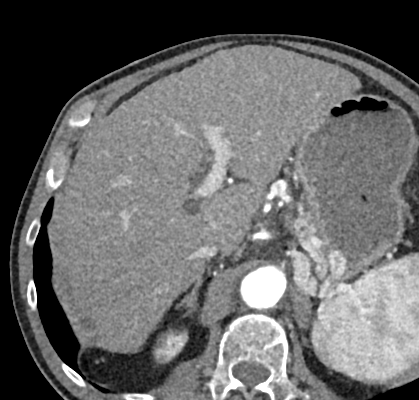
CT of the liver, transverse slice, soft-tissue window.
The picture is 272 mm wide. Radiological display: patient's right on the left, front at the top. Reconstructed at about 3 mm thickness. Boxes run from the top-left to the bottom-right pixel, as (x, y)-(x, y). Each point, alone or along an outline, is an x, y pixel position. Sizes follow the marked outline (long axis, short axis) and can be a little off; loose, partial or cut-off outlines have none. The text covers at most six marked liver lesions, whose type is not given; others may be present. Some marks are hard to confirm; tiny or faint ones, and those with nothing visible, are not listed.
FINDINGS: Three focal liver lesions are marked on this slice. (1) 12 by 10 mm hypoattenuating focal lesion in the liver, outline (189, 199) (195, 200) (199, 205) (199, 210) (195, 214) (189, 214) (183, 208) (183, 203). (2) Hypoattenuating focal lesion, in the liver, at (196, 178). (3) 10 by 9 mm hypoattenuating focal lesion in the right liver lobe, toward the back, outline (85, 317) (91, 319) (94, 325) (93, 328) (87, 330) (81, 327) (79, 321). Lesion 1 is hypoattenuating to the liver parenchyma by about 60 HU (10 versus 70 HU). Its margin is well defined.
Conclusion: Three liver lesions on this slice. All are hypoattenuating to the liver.